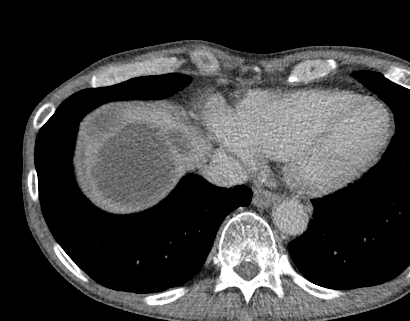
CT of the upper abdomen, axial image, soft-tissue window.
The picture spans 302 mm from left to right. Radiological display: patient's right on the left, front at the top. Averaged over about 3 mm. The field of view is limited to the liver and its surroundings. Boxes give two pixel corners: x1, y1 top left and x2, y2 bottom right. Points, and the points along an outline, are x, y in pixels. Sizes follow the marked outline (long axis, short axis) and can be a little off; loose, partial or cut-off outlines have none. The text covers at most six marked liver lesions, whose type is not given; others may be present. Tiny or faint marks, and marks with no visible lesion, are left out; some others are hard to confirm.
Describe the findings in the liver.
There is a hypoattenuating lesion mostly in the right hepatic lobe, subcapsular, measuring about 8.2 x 6.5 cm overall.
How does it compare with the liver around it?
It measures about 25 HU against about 70 HU in the liver around it. It may consist of adjoining lesions.
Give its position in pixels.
Its outline runs through 109,107 119,109 124,120 129,123 145,122 163,131 180,129 192,145 192,151 187,155 173,152 175,174 170,186 157,199 146,205 125,207 105,199 90,178 90,169 101,143 87,136 83,127 90,116.